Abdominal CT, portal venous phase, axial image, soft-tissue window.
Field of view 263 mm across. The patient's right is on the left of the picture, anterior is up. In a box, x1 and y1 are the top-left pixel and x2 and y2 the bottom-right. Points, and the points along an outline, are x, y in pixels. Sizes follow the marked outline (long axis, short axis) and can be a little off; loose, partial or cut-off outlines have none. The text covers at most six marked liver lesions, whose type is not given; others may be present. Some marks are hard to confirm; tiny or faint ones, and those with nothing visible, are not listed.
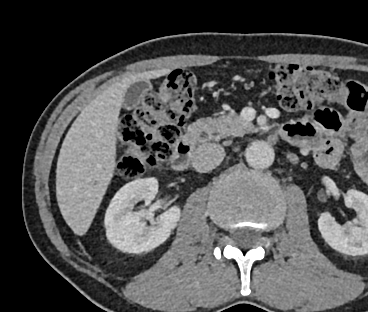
{"findings": "A hypoattenuating lesion is seen in the right liver lobe; it measures about 0.3 cm on this slice. It is too small to characterize.", "position": "Its bounding box is x1=93 y1=181 x2=96 y2=184.", "impression": "Hypoattenuating lesion in the right liver lobe, 3 mm on this slice."}